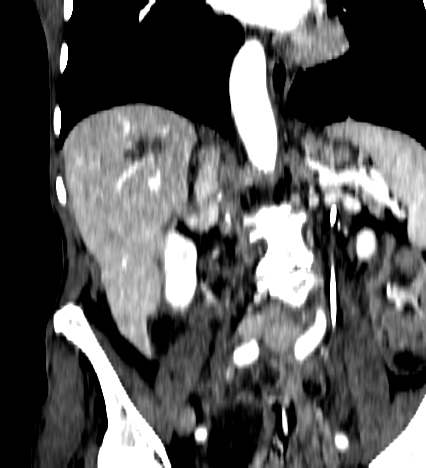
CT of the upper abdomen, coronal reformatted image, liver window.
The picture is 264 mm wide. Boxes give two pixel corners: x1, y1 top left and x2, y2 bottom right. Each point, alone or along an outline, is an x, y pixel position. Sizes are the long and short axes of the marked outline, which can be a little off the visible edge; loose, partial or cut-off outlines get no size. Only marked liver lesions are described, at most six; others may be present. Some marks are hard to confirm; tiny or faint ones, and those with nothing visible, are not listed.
FINDINGS: Hypoattenuating lesion in the right lobe, about 2.3 x 1.3 cm. It measures about 65 HU against about 120 HU in the liver around it. It lies within x1=125 y1=137 x2=161 y2=161.
Conclusion: Hypoattenuating lesion in the right lobe, up to 2.3 cm here.